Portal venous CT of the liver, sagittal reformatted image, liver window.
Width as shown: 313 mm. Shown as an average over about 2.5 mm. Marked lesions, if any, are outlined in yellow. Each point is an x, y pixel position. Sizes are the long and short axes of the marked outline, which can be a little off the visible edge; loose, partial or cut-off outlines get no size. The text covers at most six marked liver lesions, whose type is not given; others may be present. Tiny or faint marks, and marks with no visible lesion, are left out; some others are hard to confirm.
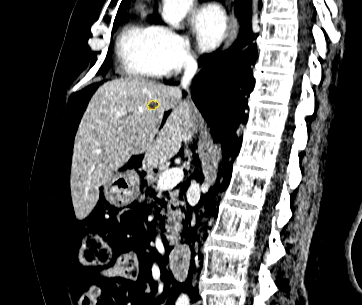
- Findings: This plane shows a hypoattenuating lesion in the left lobe, about 0.8 cm.
- Impression: Hypoattenuating lesion in the left lobe, 8 mm on this plane.